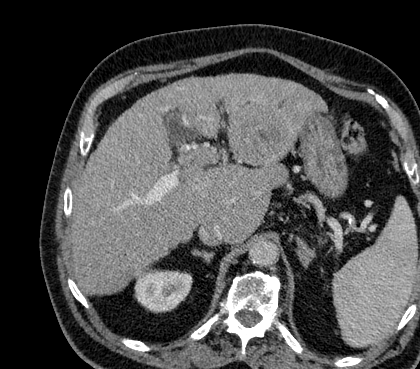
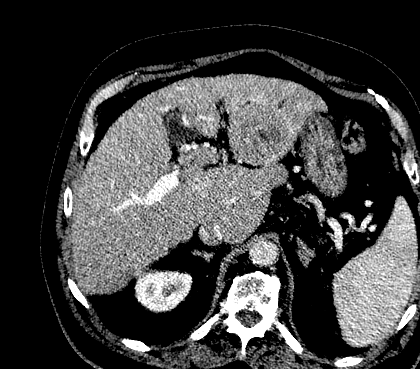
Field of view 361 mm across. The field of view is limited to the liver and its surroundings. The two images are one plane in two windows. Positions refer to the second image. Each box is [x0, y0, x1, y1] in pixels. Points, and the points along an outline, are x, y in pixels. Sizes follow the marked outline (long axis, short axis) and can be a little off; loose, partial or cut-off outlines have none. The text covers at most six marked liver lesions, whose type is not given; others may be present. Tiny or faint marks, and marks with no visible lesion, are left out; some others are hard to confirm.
Portal venous CT of the liver, axial slice, shown in an abdominal window and a narrow liver window.
Findings: This slice shows a round heterogeneously enhancing mass in the left liver lobe, about 47 by 40 mm. Outline: 252,105 262,105 269,108 279,119 284,128 287,130 288,133 287,140 278,152 256,156 250,154 240,143 238,138 238,118 247,108.
Summary: Round heterogeneously enhancing mass, 4.7 cm, in the left liver lobe.